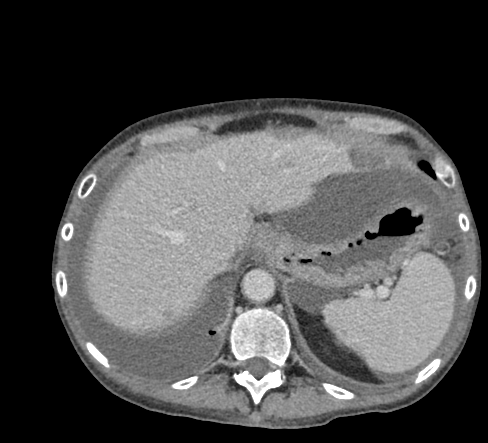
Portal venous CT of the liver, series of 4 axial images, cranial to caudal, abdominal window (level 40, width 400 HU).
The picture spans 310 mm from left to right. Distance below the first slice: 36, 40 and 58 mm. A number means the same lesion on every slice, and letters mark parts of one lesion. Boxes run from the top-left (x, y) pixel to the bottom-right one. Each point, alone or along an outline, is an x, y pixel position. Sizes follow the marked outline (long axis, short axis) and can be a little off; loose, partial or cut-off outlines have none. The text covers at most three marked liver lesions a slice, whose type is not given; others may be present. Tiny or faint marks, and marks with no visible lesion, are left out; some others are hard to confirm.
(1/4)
Two focal liver lesions are marked on this slice. (1) Hypoattenuating lesion, in the left hepatic lobe, at (359, 151). (2) Hypoattenuating, poorly enhancing lesion, 21 by 6 mm, in the left lobe, abutting the liver capsule, within (271, 128) to (304, 137).
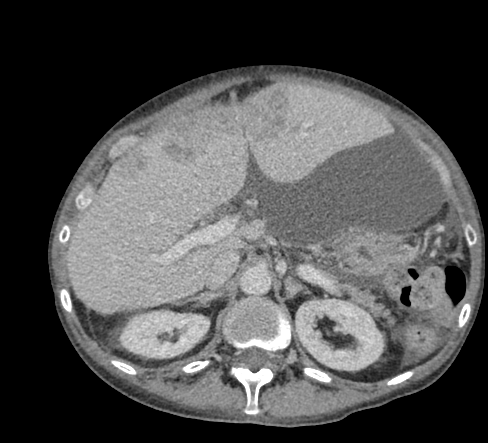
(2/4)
Two focal liver lesions are marked on this slice. (3) Large hypoattenuating mass lesion, mostly in the left hepatic lobe, at (188, 131). (4) Hypoattenuating lesion, 19 by 14 mm, in the liver, within (117, 153) to (145, 177). Lesion 3 measures about 80 HU against about 105 HU in the liver around it. It could be a cluster of lesions or two adjacent lesions that have merged.
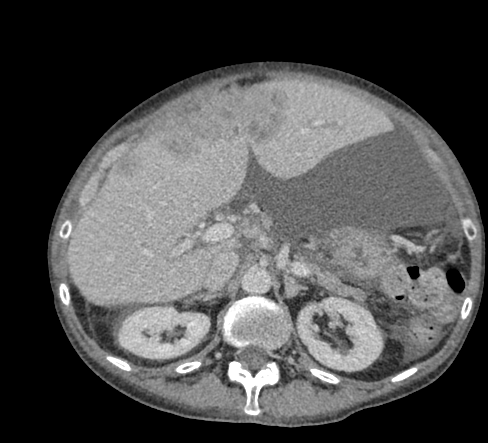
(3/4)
Two marked liver lesions are seen on this slice. (3) Hypoattenuating mass, 84 by 32 mm overall, mostly in the left hepatic lobe, within (162, 89) to (285, 159). (4) Hypoattenuating lesion, 16 by 14 mm, in the liver, within (117, 155) to (140, 177). Lesion 3 measures about 75 HU against about 105 HU in the liver around it. Its outline is notched, as when neighboring lesions touch.
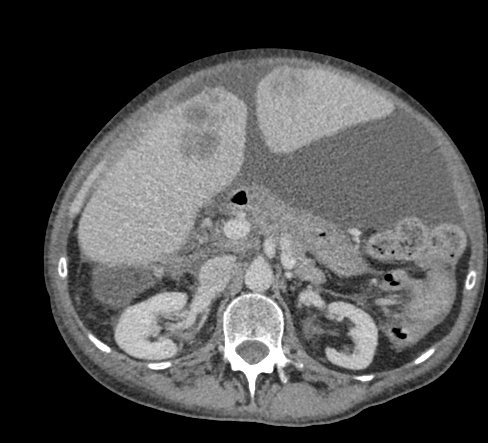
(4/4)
This slice shows two marked liver lesions. (3) Hypoattenuating mass, 49 by 26 mm, mainly in the left lobe, within (179, 89) to (226, 160). (5) Oval hypoattenuating focal lesion, 26 by 17 mm, in the left lobe, within (267, 70) to (307, 98). Lesion 3's attenuation is about 65 HU; the adjacent liver is about 105 HU. It enhances only in part, measuring from about 35 to 95 HU.
IMPRESSION: These slices show five marked liver lesions.